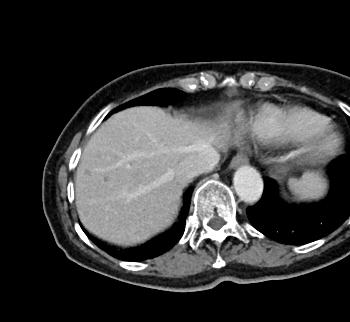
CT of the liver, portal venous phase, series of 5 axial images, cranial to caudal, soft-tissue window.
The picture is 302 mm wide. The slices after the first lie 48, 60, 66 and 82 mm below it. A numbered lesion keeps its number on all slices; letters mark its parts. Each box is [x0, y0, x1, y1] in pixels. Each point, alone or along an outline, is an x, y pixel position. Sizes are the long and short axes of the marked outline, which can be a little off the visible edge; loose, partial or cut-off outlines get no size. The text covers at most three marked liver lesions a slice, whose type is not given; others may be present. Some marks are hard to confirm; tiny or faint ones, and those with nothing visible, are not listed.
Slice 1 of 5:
Two focal liver lesions are marked on this slice. (1) Hypoattenuating lesion, 5 mm, in the right hepatic lobe, within [85, 170, 89, 174]. (2) Hypoattenuating lesion, 4 mm, in the right lobe, within [104, 177, 107, 180]. Both are too small to characterize.
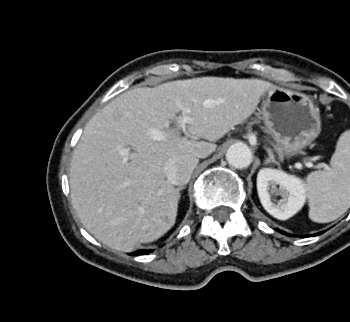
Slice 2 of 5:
(3) This slice shows a hypoattenuating lesion in the right hepatic lobe, toward the back, about 4 mm. At this size it is too small to characterize. It lies within [165, 218, 168, 221].
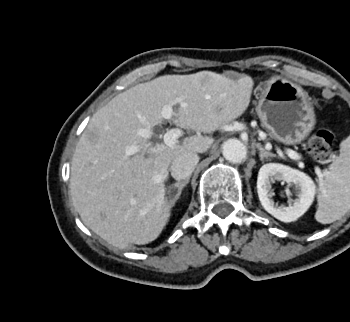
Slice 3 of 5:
This slice shows at least six marked liver lesions. (4) Round hypoattenuating lesion, 14 by 12 mm, in the right lobe, within [86, 129, 99, 143]. (5) 12 by 11 mm rounded hypoattenuating lesion in the left hepatic lobe, within [201, 74, 213, 85]. (6) Hypoattenuating lesion, 8 mm, in the liver, within [214, 105, 223, 113]. Lesion 6 is too small to characterize. Lesion 4 measures about 90 HU against about 115 HU in the liver around it.
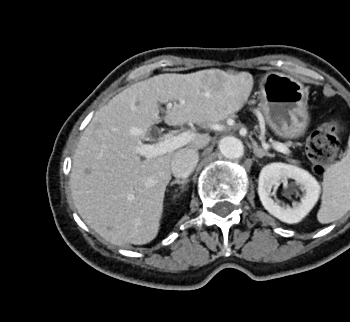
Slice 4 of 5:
At least four marked liver lesions are seen on this slice. (5) Hypoattenuating lesion, 22 by 17 mm, in the left liver lobe, within [201, 72, 225, 91]. (7) 6 mm hypoattenuating focal lesion in the right hepatic lobe, within [84, 168, 90, 174]. (8) Hypoattenuating focal lesion, 4 mm, in the right liver lobe, within [95, 123, 99, 127]. Lesions 7 and 8 are too small to characterize. Lesion 5 measures about 105 HU against about 125 HU in the liver around it.
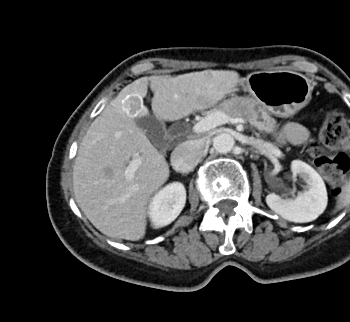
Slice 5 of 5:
This slice shows two marked liver lesions. (9) Rounded faintly hypoattenuating lesion, 17 by 15 mm, in the right lobe, toward the front, within [123, 96, 141, 112]. (10) 11 by 10 mm hypoattenuating lesion in the right hepatic lobe, within [103, 166, 113, 177]. Lesion 9 measures about 110 HU against about 125 HU in the liver around it.
Conclusion: More than 15 liver lesions are marked in the scan in both lobes. The largest has a longest axial diameter of 22 mm over all slices, spans 24 mm from top to bottom and holds about 4.4 mL.